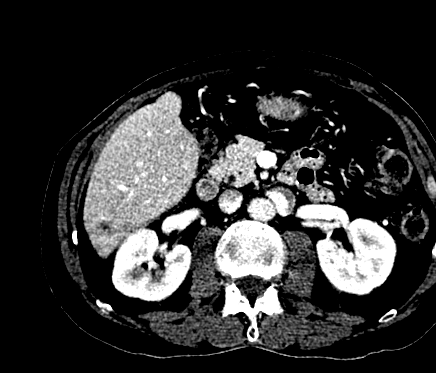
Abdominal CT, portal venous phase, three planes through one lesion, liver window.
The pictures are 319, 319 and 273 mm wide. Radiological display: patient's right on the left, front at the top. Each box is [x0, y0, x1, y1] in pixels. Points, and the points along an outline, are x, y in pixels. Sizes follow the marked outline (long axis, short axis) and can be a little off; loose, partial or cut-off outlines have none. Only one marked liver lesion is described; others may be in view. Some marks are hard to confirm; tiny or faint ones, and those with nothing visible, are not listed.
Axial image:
This slice shows an oval hypoattenuating, poorly enhancing lesion in the right lobe, about 1.3 x 1.0 cm. It measures about 60 HU against about 100 HU in the liver around it. It lies within [97, 222, 114, 235].
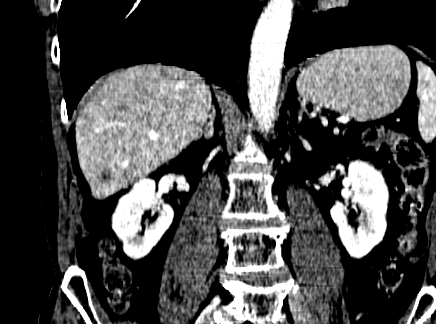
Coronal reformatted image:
1.2 x 1.0 cm. Location on the image: [98, 170, 113, 183].
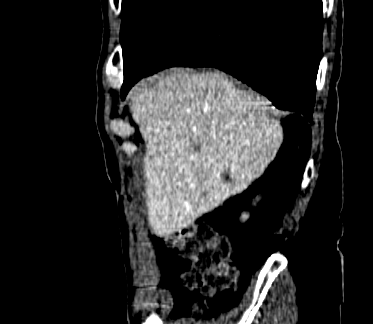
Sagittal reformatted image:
1.1 x 1.0 cm. It lies within [222, 170, 234, 183].
Impression: The lesion spans 13 mm transverse, 10 mm anteroposterior and 10 mm craniocaudal, volume about 0.6 mL.